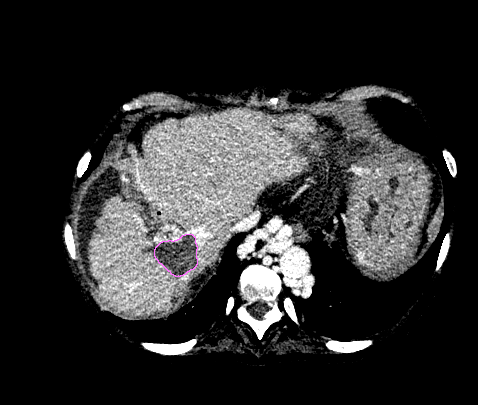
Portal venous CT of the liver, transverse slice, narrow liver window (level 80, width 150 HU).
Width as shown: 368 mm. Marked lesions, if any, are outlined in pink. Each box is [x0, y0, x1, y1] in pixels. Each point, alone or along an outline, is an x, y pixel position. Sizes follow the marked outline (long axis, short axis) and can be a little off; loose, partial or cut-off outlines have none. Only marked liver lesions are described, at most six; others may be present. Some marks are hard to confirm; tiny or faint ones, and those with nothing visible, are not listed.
Description: Rounded poorly enhancing, hypoattenuating lesion in the right liver lobe, about 3.4 x 3.3 cm. It is hypoattenuating to the liver parenchyma by about 50 HU (50 versus 100 HU).
Summary: Rounded poorly enhancing, hypoattenuating lesion in the right liver lobe, up to 3.4 cm here.